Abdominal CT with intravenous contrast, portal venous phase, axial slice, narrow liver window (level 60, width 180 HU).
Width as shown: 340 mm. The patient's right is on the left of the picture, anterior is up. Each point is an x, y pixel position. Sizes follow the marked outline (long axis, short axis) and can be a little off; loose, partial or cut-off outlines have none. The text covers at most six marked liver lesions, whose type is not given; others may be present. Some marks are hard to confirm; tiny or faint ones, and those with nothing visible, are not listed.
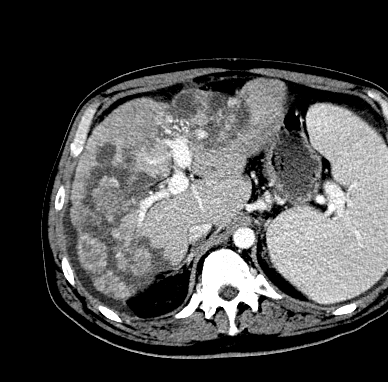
One marked liver lesion appears as three separate parts on this slice. (1a) Large poorly enhancing, hypoattenuating part in the right hepatic lobe, at (111, 192). (1b) Hypoattenuating part, in the left lobe, at (228, 117). (1c) Rounded poorly enhancing, hypoattenuating part, 28 x 26 mm, mainly in the left lobe, at (185, 106). Part 1a measures about 55 HU against about 85 HU in the liver around it. It could be a cluster of lesions or two adjacent lesions that have merged.